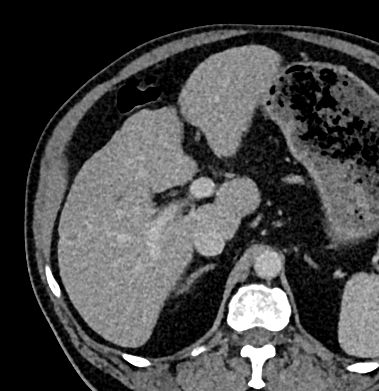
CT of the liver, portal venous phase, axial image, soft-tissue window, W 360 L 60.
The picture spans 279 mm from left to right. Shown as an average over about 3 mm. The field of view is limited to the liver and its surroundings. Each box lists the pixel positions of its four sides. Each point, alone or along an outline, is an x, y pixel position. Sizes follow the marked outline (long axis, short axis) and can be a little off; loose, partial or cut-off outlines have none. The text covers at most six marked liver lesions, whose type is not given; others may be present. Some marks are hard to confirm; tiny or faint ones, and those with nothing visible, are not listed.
On this image: Hypoattenuating lesion in the right liver lobe. Location on the image: (67, 239).
IMPRESSION: Hypoattenuating lesion in the right liver lobe.